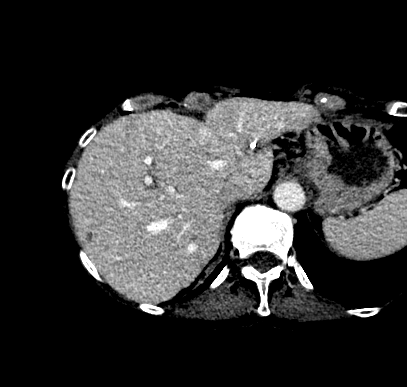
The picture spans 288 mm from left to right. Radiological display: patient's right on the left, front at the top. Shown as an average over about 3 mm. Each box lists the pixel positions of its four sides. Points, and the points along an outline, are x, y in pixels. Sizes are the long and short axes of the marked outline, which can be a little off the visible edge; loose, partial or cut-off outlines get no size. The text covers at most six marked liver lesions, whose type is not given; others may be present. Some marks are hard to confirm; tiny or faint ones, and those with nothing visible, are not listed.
Abdominal CT with intravenous contrast, portal venous phase, axial slice, liver window, W 180 L 110.
Description: There is a hypoattenuating lesion in the right lobe, measuring about 4 mm. It is too small to characterize. Its bounding box is left=87, top=233, right=91, bottom=239.
IMPRESSION: Hypoattenuating lesion in the right lobe, 4 mm on this slice.